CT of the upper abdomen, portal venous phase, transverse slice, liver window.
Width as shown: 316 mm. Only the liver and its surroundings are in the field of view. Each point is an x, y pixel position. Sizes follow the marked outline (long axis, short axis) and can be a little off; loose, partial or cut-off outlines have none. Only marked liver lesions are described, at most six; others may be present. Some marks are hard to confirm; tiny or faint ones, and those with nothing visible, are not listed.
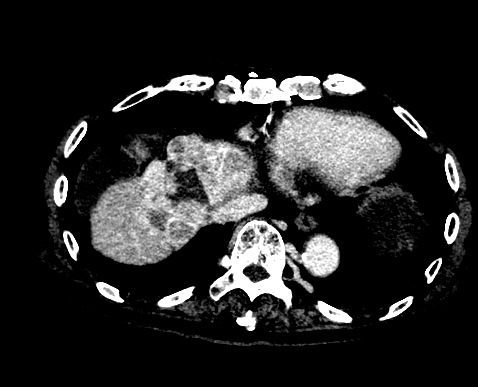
- Findings: One marked liver lesion appears as three separate parts on this slice. (1a) Large part with heterogeneous contrast enhancement mainly in the right lobe, at (186, 178). (1b) 1.3 x 1.1 cm hypoattenuating part in the right liver lobe, at (158, 217). (1c) Hypoattenuating part, in the right liver lobe, at (182, 232).
- Appearance: Part 1a ranges from about 40 to 165 HU. Its outline is notched, as when neighboring lesions touch.